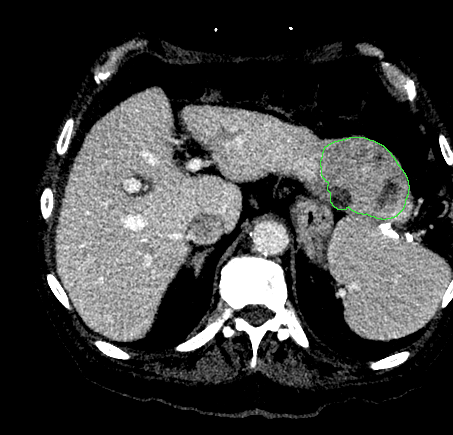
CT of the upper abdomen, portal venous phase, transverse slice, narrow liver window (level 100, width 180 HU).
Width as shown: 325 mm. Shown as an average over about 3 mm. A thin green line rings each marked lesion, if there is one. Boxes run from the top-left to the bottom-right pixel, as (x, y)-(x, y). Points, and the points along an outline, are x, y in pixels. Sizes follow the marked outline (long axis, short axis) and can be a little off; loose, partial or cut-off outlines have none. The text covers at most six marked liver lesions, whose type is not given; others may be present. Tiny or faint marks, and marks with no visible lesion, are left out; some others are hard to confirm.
On this image: This slice shows a mass lesion with heterogeneous contrast enhancement mostly in the left hepatic lobe, subcapsular, about 7.0 x 5.5 cm. Its values run from about 55 to 125 HU.
Summary: Mass lesion with heterogeneous contrast enhancement mostly in the left hepatic lobe, up to 7.0 cm here.